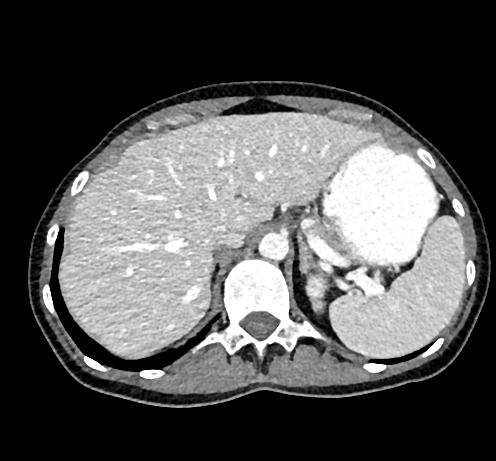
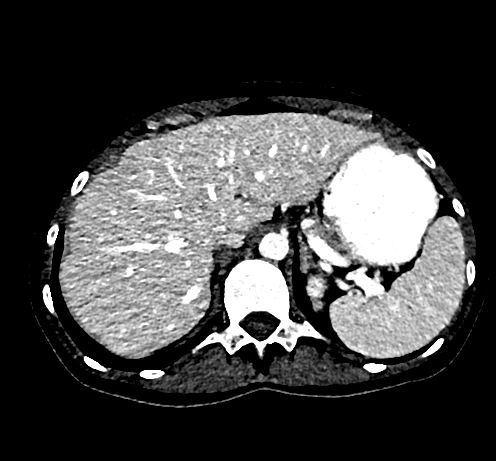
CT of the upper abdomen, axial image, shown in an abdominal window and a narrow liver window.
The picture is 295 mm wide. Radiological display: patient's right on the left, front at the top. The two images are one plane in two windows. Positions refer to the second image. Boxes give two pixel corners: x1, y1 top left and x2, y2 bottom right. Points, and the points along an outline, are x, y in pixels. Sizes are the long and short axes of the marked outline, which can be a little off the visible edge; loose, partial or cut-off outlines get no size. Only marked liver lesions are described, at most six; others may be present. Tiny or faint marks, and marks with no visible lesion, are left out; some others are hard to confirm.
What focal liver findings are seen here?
No focal liver lesion is marked on this slice. The liver measures about 150 HU.